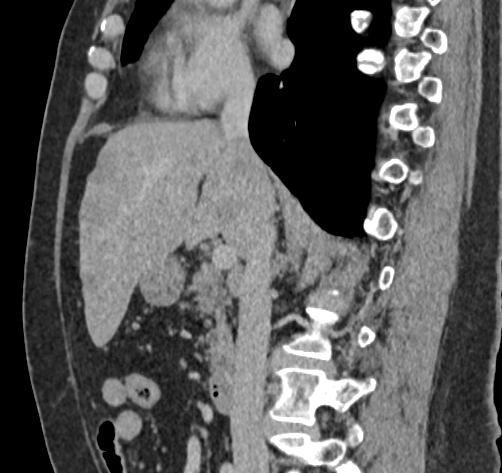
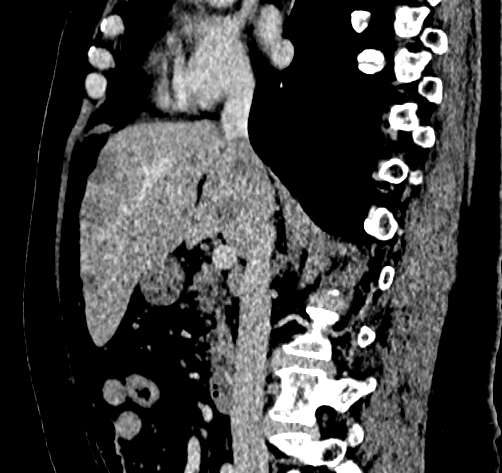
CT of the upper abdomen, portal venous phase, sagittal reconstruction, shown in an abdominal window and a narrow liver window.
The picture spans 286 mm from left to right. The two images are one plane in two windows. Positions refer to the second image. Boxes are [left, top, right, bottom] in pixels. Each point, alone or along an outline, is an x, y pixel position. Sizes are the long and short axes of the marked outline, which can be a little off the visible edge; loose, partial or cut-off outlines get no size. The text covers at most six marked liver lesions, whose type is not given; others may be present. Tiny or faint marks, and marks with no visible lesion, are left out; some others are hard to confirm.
FINDINGS: There are at least five marked areas on this plane; they are parts of at least four liver lesions. (1) 1.6 x 1.4 cm rounded slightly hypoattenuating lesion in the liver, outline 224,196 233,198 239,207 238,215 229,222 223,222 215,213 216,202. (2a) Hypoattenuating part, 1.6 x 1.3 cm, in the left hepatic lobe, subcapsular, outline 88,196 97,198 103,210 101,218 94,222 86,222 82,216 83,203. (2b) Ovoid hypoattenuating part, 1.6 x 1.2 cm, in the left lobe, subcapsular, outline 102,156 107,156 113,165 116,175 113,180 93,180 93,175. (3) Hypoattenuating lesion in the left liver lobe, at (191, 161). This plane passes near its edge. (4) 0.9 cm hypoattenuating lesion in the left lobe, subcapsular, outline 89,275 93,275 99,281 97,287 91,288 90,290 88,290 85,285 85,279. Lesion 1 is hypoattenuating to the liver parenchyma by about 15 HU (65 versus 80 HU).
Conclusion: Multiple liver lesions. All are hypoattenuating to the liver.